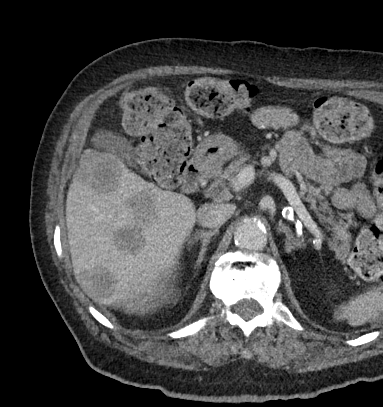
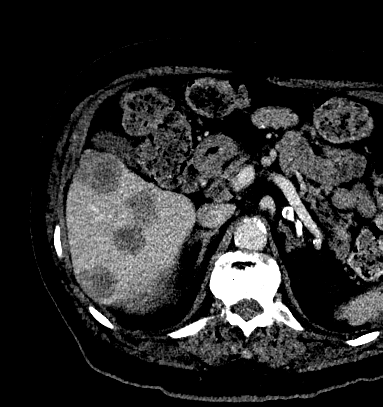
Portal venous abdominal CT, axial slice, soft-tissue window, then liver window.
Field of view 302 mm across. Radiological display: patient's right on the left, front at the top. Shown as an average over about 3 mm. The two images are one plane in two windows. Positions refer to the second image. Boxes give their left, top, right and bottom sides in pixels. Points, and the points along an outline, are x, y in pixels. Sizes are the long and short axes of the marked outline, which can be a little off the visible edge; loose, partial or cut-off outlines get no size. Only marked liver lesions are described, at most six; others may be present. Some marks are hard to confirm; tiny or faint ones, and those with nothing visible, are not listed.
{"findings": "Three marked liver lesions are seen on this slice. (1) Hypoattenuating, poorly enhancing lesion in the right hepatic lobe, at (129, 239). This slice passes near its lower end. (2) Round poorly enhancing, hypoattenuating mass, 38 x 34 mm, in the right hepatic lobe, outline (86, 152) (103, 153) (117, 159) (120, 163) (122, 172) (119, 179) (119, 184) (115, 190) (108, 193) (97, 193) (75, 179) (76, 169) (83, 155). (3) 33 x 26 mm hypoattenuating, poorly enhancing mass lesion in the right hepatic lobe, posteriorly, outline (97, 266) (107, 268) (115, 275) (117, 279) (115, 291) (113, 294) (103, 299) (96, 299) (87, 294) (78, 279) (78, 273) (81, 270) (90, 269).", "appearance": "Lesion 1's attenuation is about 60 HU; the adjacent liver is about 100 HU. It may consist of adjoining lesions.", "impression": "Multiple liver lesions in the right lobe. All are hypoattenuating to the liver."}